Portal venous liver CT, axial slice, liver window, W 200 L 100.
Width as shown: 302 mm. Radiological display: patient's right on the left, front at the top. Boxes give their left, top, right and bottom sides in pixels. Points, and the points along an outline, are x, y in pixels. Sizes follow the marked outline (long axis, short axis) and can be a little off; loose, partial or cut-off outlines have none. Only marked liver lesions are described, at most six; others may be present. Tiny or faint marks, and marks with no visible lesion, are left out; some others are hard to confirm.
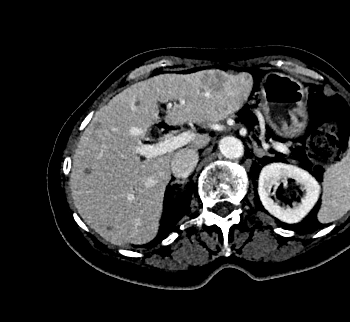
- Findings: At least four marked liver lesions are seen on this slice. (1) 2.2 x 1.7 cm hypoattenuating focal lesion in the left hepatic lobe, within left=201, top=72, right=225, bottom=91. (2) 0.6 cm hypoattenuating lesion in the right hepatic lobe, within left=84, top=168, right=90, bottom=174. (3) Hypoattenuating lesion, 0.4 cm, in the right hepatic lobe, within left=95, top=123, right=99, bottom=127. (4) 0.4 cm hypoattenuating lesion in the right liver lobe, toward the back, within left=107, top=226, right=111, bottom=229. At this size, lesions 2, 3 and 4 are too small to characterize.
- Appearance: Lesion 1 is hypoattenuating to the liver parenchyma by about 20 HU (105 versus 125 HU).
- Impression: Multiple liver lesions in both lobes, up to 2.2 cm here. All are hypoattenuating to the liver.